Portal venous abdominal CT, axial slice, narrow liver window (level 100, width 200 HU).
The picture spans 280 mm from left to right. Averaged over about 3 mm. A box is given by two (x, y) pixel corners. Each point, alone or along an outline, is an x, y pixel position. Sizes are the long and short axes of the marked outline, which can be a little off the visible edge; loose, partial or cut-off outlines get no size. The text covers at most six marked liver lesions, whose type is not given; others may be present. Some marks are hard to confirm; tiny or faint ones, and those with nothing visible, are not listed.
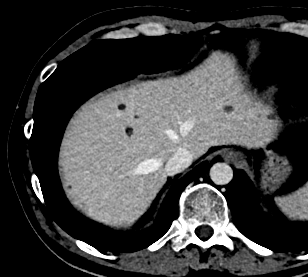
Six focal liver lesions are marked on this slice. (1) Hypoattenuating lesion, 8 mm, in the right lobe, within (125, 127)-(132, 135). (2) Hypoattenuating lesion, 8 mm, in the left lobe, within (224, 106)-(232, 112). (3) 7 mm hypoattenuating focal lesion in the liver, within (118, 104)-(124, 109). (4) Hypoattenuating lesion, 7 by 4 mm, in the left hepatic lobe, within (268, 115)-(275, 119). (5) Hypoattenuating focal lesion, 4 mm, in the liver, within (136, 116)-(139, 119). (6) Hypoattenuating focal lesion, 3 mm, in the right lobe, posteriorly, within (68, 186)-(71, 188). At this size, lesions 1, 3, 4, 5 and 6 are too small to characterize.